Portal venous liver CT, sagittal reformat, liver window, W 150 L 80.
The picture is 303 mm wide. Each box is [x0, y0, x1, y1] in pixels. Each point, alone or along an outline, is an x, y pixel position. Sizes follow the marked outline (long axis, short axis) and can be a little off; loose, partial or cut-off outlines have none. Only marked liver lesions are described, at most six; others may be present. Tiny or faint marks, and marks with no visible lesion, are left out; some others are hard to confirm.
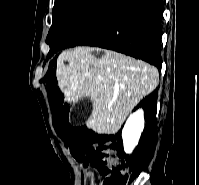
This plane shows at least two marked liver lesions. (1) Hypoattenuating lesion in the right hepatic lobe, abutting the liver capsule, at (96, 52). (2) Round poorly enhancing, hypoattenuating focal lesion, 10 by 9 mm, in the liver, outline 64,60 67,60 68,62 67,65 64,65 64,63 63,62. Lesion 1 is hypoattenuating to the liver parenchyma by about 45 HU (65 versus 110 HU).